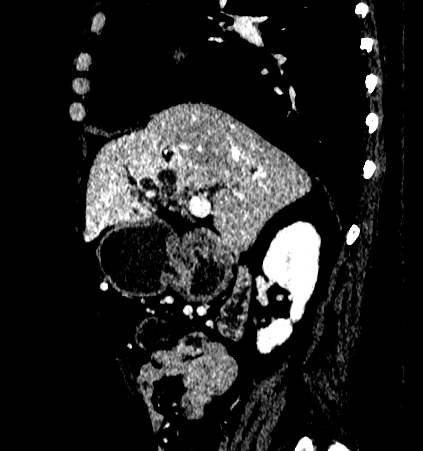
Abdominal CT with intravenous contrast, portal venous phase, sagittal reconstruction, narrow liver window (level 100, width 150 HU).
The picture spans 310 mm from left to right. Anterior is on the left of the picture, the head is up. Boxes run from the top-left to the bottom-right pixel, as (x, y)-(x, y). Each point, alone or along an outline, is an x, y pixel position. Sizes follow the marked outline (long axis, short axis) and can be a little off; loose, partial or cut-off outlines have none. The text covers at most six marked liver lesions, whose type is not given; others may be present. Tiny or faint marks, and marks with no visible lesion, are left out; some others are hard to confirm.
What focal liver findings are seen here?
An oval hypoattenuating lesion is seen in the liver; it measures about 20 x 15 mm on this plane.
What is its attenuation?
It is hypoattenuating to the liver parenchyma by about 85 HU (35 versus 120 HU). Its margin is well defined.
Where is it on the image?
It lies within (158, 167)-(177, 193).